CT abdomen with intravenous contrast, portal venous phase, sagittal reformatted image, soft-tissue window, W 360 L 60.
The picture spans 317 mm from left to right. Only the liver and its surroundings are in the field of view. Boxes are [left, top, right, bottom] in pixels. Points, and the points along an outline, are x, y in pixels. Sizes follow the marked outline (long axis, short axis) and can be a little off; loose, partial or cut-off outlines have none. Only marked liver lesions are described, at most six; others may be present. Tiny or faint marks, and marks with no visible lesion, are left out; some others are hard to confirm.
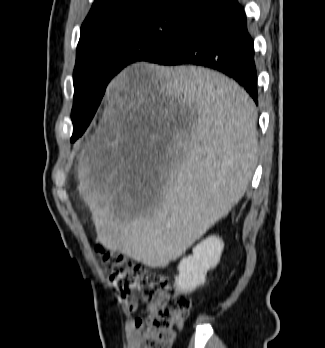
Findings: There is a large poorly enhancing, hypoattenuating lesion in the right hepatic lobe, subcapsular. It measures about 35 HU against about 85 HU in the liver around it. Location on the image: (145, 136).
Summary: Large poorly enhancing, hypoattenuating lesion in the right hepatic lobe on this plane.